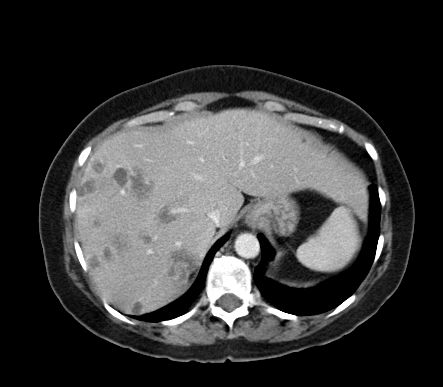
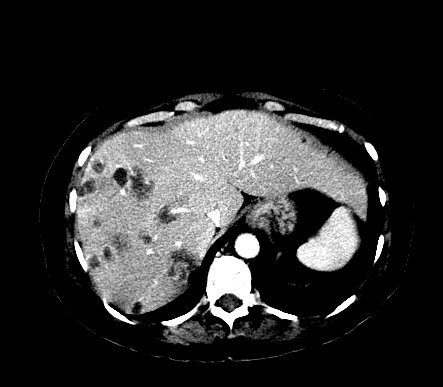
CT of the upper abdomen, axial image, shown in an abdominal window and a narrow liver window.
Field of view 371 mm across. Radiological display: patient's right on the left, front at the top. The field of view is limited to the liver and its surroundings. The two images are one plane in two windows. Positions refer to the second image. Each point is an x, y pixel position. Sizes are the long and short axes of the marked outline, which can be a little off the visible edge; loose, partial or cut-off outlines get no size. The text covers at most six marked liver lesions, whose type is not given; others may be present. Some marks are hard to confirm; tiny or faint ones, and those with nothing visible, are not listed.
- Findings: There are 12 marked areas on this slice; they are parts of nine liver lesions. (1) Rounded hypoattenuating focal lesion, 28 by 25 mm, in the liver, subcapsular, at (181, 262). (2a) Lobulated hypoattenuating part mainly in the right lobe, 35 by 20 mm overall, at (141, 188). (2b) 17 by 11 mm ovoid hypoattenuating part in the right hepatic lobe, at (90, 186). (3) 12 by 11 mm rounded hypoattenuating lesion in the right lobe, at (164, 216). (2c) Hypoattenuating part, 12 by 10 mm, in the right hepatic lobe, at (98, 167). (4) Round hypoattenuating focal lesion, 11 by 10 mm, in the right hepatic lobe, toward the back, at (93, 262).
- Appearance: Lesion 1's attenuation is about 55 HU; the adjacent liver is about 105 HU. It is heterogeneous, ranging from about 25 to 85 HU.
- Impression: Multiple liver lesions in both lobes, up to 3.5 cm here. All are hypoattenuating to the liver.